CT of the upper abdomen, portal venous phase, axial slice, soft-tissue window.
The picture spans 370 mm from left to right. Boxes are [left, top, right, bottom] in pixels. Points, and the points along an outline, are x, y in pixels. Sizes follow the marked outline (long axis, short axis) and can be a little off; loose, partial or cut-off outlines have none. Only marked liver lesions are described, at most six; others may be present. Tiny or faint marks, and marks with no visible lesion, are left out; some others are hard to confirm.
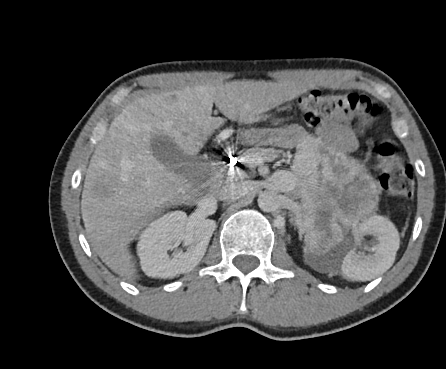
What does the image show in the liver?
There is a round hypoattenuating lesion in the right lobe, measuring about 25 x 23 mm.
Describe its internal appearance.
It measures about 70 HU against about 90 HU in the liver around it.
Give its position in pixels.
Its edge follows 101,170 110,173 115,179 115,184 112,189 113,190 112,194 109,197 103,199 95,197 90,190 91,175 94,172.